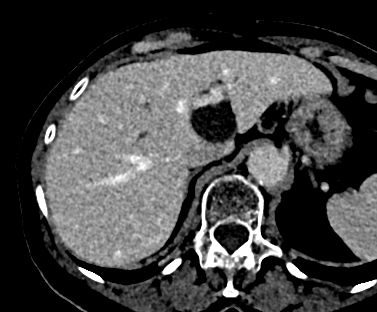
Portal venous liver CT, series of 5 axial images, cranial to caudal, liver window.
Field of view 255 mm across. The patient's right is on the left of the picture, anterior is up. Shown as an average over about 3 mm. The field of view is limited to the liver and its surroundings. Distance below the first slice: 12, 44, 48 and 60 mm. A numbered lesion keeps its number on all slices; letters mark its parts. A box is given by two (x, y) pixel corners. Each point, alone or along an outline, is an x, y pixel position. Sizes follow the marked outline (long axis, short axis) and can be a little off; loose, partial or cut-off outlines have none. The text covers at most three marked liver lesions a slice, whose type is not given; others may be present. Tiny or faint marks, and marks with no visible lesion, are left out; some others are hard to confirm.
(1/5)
(1) There is a hypoattenuating focal lesion in the liver, measuring about 31 x 27 mm. It measures about 15 HU against about 115 HU in the liver around it. Its margin is well defined. Its bounding box is (191, 104)-(235, 142).
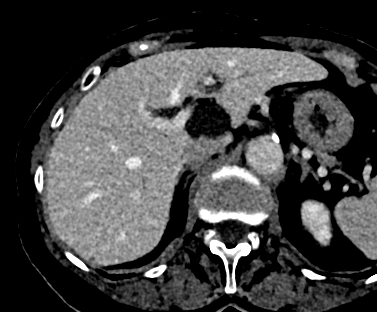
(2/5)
(1) This slice shows a hypoattenuating focal lesion in the liver, about 30 x 24 mm. It is hypoattenuating to the liver parenchyma by about 90 HU (15 versus 105 HU). It is well defined. Position: (187, 104)-(230, 137).
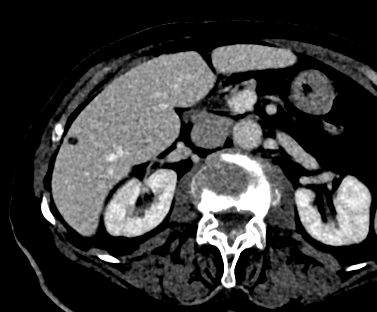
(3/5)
(2) There is a hypoattenuating lesion in the right lobe, measuring about 7 mm. At this size it is too small to characterize. Location on the image: (68, 137)-(77, 144).
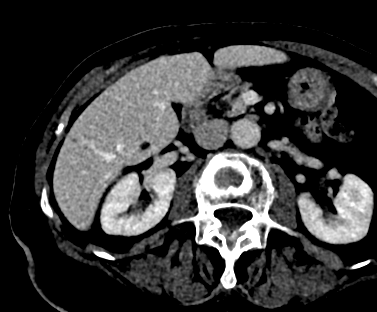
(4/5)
(3) A hypoattenuating focal lesion is seen in the right lobe; it measures about 7 mm on this slice. At this size it is too small to characterize. Location on the image: (140, 142)-(149, 150).
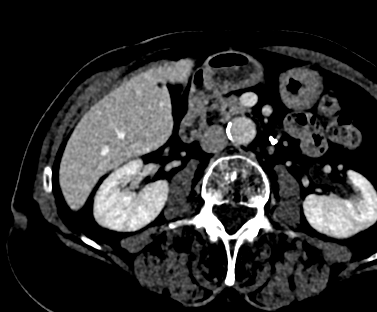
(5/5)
(4) A hypoattenuating focal lesion is seen in the liver; it measures about 5 mm on this slice. At this size it is too small to characterize. Position: (156, 82)-(162, 88).
Conclusion: Four liver lesions are marked in the scan. The largest has a longest axial diameter of 31 mm over all slices, spans 37 mm from top to bottom and holds about 16 mL.